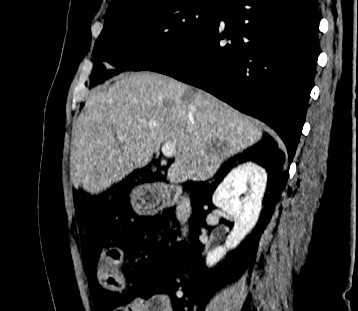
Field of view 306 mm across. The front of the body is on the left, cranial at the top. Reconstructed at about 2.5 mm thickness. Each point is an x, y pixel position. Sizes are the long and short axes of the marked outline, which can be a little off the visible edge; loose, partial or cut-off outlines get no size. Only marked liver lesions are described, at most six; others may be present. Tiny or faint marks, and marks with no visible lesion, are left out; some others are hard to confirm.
Liver CT with intravenous contrast, portal venous phase, sagittal reformat, liver window.
On this image: Three focal liver lesions are marked on this plane. (1) 22 x 18 mm hypoattenuating focal lesion in the right hepatic lobe, at (216, 147). (2) 15 x 12 mm hypoattenuating lesion in the liver, abutting the liver capsule, at (188, 96). (3) 8 mm hypoattenuating lesion in the liver, at (167, 103). At this size, lesion 3 is too small to characterize. Lesion 1 is hypoattenuating to the liver parenchyma by about 25 HU (55 versus 80 HU).
Conclusion: Multiple liver lesions, up to 2.2 cm here. All are hypoattenuating to the liver.